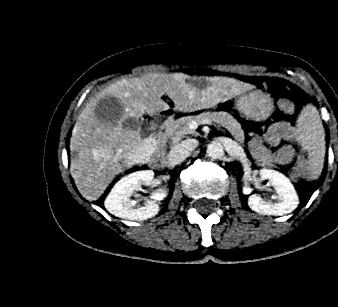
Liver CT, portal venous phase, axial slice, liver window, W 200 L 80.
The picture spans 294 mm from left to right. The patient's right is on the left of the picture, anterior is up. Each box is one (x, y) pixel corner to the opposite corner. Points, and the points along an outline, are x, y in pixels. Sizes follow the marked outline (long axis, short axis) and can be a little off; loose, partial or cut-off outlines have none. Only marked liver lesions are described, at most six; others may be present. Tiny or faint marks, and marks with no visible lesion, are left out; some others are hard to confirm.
Description: This slice shows at least three marked liver lesions. (1) 43 x 27 mm poorly enhancing, hypoattenuating lesion in the right liver lobe, anteriorly, within (93, 95) to (139, 129). (2) Hyperattenuating lesion, in the right lobe, at (146, 152). It is larger on the slices above. (3) Hypoattenuating, poorly enhancing lesion, in the left liver lobe, abutting the liver capsule, at (201, 83). Lesion 1's attenuation is about 50 HU; the adjacent liver is about 95 HU.
IMPRESSION: Multiple liver lesions in both lobes, up to 4.3 cm here.